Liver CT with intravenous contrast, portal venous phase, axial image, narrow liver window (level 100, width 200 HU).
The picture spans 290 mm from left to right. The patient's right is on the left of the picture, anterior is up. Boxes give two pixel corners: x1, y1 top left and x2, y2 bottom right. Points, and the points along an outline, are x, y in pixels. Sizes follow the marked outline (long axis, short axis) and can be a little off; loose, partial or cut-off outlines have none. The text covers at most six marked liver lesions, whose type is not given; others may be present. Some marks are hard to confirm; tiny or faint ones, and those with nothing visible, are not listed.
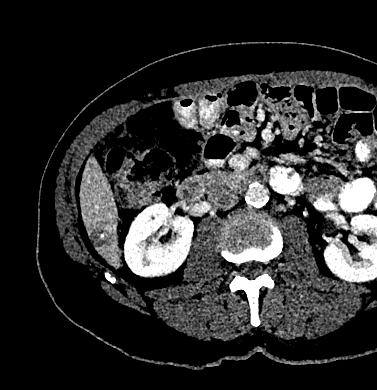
Findings: There is a round hypoattenuating focal lesion in the right hepatic lobe, abutting the liver capsule, measuring about 1.4 x 1.3 cm. It measures about 75 HU against about 110 HU in the liver around it. It lies within x1=91 y1=230 x2=107 y2=246.
IMPRESSION: Round hypoattenuating focal lesion in the right hepatic lobe, 1.4 cm on this slice.